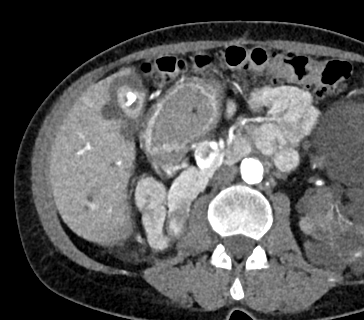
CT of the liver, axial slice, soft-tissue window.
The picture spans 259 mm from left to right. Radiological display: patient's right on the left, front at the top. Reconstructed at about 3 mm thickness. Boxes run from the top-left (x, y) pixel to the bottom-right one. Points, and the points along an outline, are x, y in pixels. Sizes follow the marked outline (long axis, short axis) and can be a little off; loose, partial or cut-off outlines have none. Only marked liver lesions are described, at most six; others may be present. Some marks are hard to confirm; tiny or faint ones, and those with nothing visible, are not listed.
- Findings: This slice shows at least two marked liver lesions. (1) 17 by 14 mm round hypoattenuating focal lesion in the right lobe, anteriorly, outline 110,101 118,103 122,108 124,114 121,120 107,119 102,115 103,106. (2) Hypoattenuating focal lesion, 12 by 9 mm, in the right lobe, outline 125,125 132,127 134,131 134,137 130,141 124,138 121,131.
- Appearance: Lesion 1 measures about 15 HU against about 105 HU in the liver around it. It is well circumscribed.
- Impression: Multiple liver lesions in the right lobe, up to 1.7 cm here.